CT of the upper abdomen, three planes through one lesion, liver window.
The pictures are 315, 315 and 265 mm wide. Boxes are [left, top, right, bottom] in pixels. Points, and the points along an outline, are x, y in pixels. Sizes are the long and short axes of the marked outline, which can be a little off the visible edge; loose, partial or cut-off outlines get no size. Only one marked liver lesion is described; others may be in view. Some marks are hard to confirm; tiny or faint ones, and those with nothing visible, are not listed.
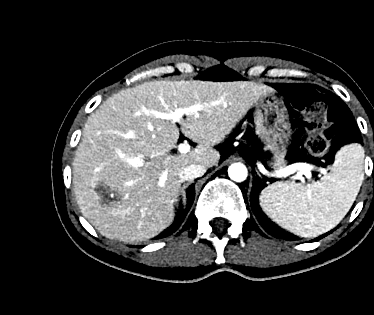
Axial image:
This slice shows a hypoattenuating lesion in the right lobe, toward the back, about 2.5 x 1.7 cm. It is hypoattenuating to the liver parenchyma by about 45 HU (75 versus 120 HU). Position: [95, 182, 121, 206].
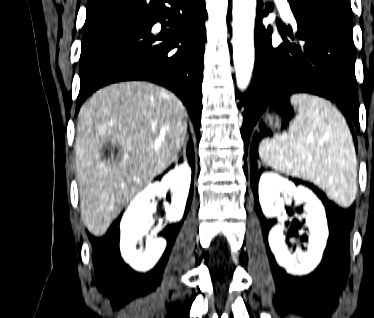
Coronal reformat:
2.6 x 2.0 cm. Its bounding box is [98, 138, 121, 168].
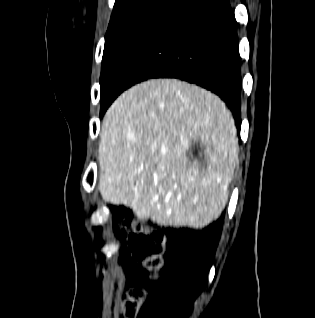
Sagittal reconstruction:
2.7 x 1.8 cm. Its bounding box is [184, 138, 207, 168].
Impression: The lesion has a longest axial diameter of 25 mm over all slices, spans 26 mm from top to bottom and holds about 5.1 mL.